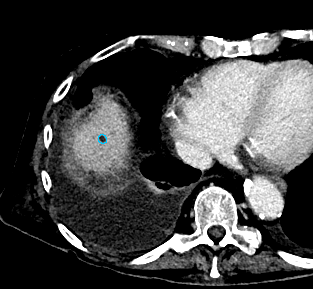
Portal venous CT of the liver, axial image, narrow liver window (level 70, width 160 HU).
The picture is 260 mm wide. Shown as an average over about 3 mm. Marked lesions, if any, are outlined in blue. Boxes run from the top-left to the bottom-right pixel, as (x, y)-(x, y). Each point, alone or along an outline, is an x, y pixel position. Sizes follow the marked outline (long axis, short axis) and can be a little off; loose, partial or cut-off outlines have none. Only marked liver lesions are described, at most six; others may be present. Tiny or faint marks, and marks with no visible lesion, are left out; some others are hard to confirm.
Description: This slice shows a hypoattenuating focal lesion in the right hepatic lobe, about 6 mm. At this size it is too small to characterize.
Conclusion: Hypoattenuating focal lesion in the right hepatic lobe, 6 mm on this slice.